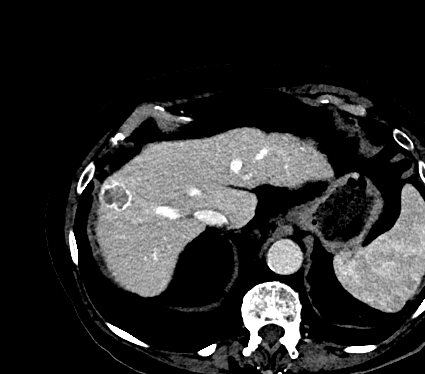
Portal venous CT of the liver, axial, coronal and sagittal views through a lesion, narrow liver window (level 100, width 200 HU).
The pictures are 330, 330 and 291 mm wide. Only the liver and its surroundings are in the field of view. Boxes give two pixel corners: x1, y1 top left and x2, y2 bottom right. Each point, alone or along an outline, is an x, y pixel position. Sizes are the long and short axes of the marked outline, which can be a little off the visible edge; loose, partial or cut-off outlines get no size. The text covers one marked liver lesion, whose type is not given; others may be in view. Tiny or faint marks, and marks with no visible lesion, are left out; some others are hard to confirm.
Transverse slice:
This slice shows a hypoattenuating lesion in the right hepatic lobe, about 20 by 15 mm. Its attenuation is about 95 HU; the adjacent liver is about 130 HU. Its outline runs through 114,187 121,188 127,195 127,201 121,207 109,204 104,200 104,191 106,189.
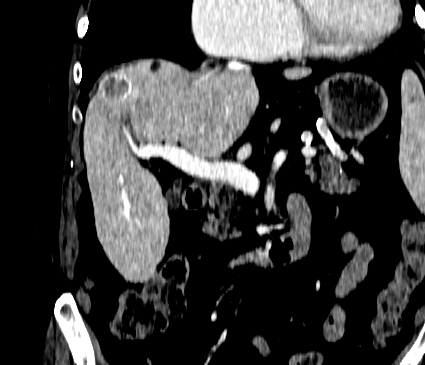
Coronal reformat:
19 by 19 mm. Its outline runs through 107,77 121,77 122,80 125,80 127,82 127,89 126,92 122,95 122,97 107,97 103,86.
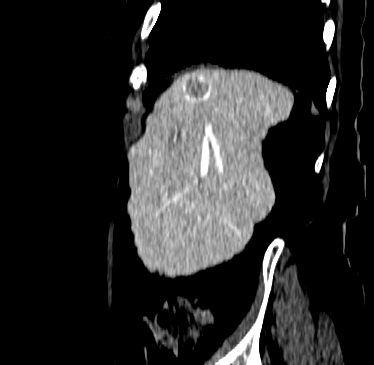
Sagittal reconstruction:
Position: (196, 87).
Summary: Hypoattenuating lesion in the right hepatic lobe.